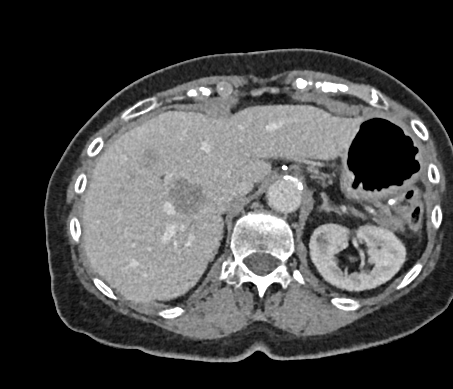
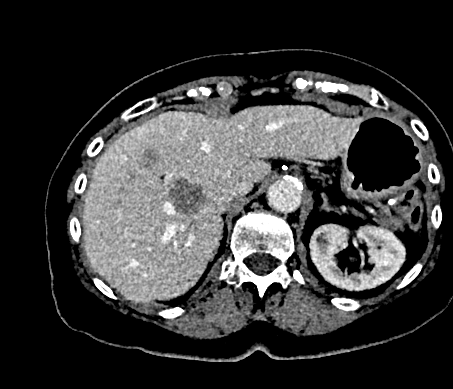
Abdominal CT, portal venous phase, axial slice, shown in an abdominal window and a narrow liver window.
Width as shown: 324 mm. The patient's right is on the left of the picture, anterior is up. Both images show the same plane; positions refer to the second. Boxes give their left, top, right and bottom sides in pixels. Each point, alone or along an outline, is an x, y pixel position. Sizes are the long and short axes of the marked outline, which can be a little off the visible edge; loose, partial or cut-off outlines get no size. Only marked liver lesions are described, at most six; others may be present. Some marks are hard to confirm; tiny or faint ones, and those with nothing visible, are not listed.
Findings: Two focal liver lesions are marked on this slice. (1) Rounded hypoattenuating lesion, 28 by 24 mm, in the right hepatic lobe, within left=169, top=179, right=206, bottom=214. (2) Hypoattenuating focal lesion in the right liver lobe, at (151, 157). This slice passes near its upper end. Lesion 1 measures about 60 HU against about 105 HU in the liver around it.
Conclusion: Two liver lesions in the right lobe, the largest 2.8 cm on this slice.